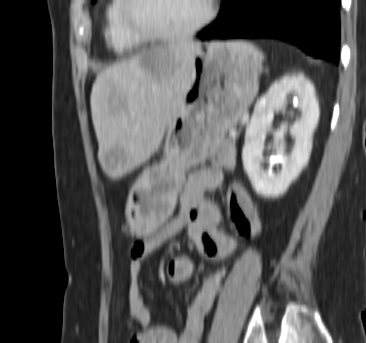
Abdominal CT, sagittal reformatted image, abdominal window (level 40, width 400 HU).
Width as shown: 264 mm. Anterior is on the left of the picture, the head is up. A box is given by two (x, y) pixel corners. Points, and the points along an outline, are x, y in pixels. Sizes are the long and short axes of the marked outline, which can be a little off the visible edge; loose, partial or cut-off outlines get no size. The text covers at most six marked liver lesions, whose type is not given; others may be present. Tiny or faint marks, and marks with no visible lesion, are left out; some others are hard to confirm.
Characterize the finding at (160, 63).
Round hypoattenuating mass in the left hepatic lobe, about 31 x 30 mm. Its attenuation is about 65 HU; the adjacent liver is about 100 HU.
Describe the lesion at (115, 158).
Rounded hypoattenuating focal lesion in the left hepatic lobe, about 22 x 20 mm. It is hypoattenuating to the liver parenchyma by about 35 HU (65 versus 100 HU).
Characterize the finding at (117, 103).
Hypoattenuating focal lesion in the left hepatic lobe, about 25 x 14 mm. It is hypoattenuating to the liver parenchyma by about 30 HU (75 versus 105 HU).